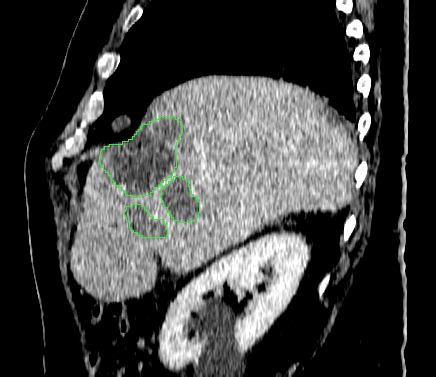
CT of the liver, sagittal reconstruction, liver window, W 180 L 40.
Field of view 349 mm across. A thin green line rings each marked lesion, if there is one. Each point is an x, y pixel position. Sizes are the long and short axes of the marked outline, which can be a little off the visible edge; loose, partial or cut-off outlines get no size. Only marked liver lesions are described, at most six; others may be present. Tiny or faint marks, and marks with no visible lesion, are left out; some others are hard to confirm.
{"findings": "This plane shows three marked areas that join into one lesion outside it. (1a) Hypoattenuating part, 73 x 53 mm, mostly in the right hepatic lobe, subcapsular, at (141, 164). (1b) 38 x 24 mm ovoid hypoattenuating part in the right lobe, at (176, 196). (1c) 38 x 19 mm hypoattenuating part in the right lobe, at (140, 222).", "appearance": "Part 1a measures about 20 HU against about 60 HU in the liver around it. Its attenuation is heterogeneous, from about -5 to 50 HU."}